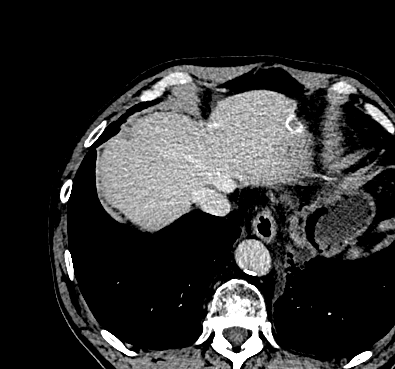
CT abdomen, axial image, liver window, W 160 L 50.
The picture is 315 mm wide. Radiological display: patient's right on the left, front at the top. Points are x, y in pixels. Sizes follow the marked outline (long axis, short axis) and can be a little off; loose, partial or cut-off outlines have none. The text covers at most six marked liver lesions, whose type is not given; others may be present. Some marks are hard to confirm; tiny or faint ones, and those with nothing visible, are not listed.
Slightly hypoattenuating focal lesion in the left liver lobe, about 14 x 11 mm. Its attenuation is about 55 HU; the adjacent liver is about 70 HU. Position: (294, 123).